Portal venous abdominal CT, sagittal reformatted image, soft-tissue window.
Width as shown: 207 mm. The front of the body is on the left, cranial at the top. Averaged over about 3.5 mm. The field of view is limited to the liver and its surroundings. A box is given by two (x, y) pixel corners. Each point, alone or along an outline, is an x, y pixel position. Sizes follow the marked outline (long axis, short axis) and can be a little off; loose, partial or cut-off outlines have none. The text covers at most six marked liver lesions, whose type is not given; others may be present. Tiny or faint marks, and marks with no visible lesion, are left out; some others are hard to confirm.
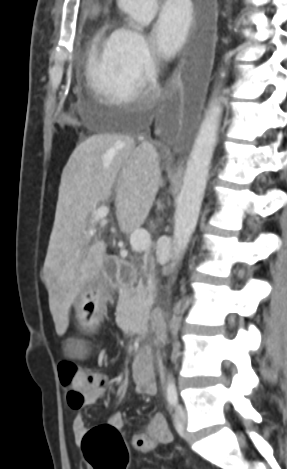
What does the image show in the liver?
A lesion with heterogeneous contrast enhancement is seen in the left liver lobe, subcapsular.
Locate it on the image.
It lies at (55, 274).